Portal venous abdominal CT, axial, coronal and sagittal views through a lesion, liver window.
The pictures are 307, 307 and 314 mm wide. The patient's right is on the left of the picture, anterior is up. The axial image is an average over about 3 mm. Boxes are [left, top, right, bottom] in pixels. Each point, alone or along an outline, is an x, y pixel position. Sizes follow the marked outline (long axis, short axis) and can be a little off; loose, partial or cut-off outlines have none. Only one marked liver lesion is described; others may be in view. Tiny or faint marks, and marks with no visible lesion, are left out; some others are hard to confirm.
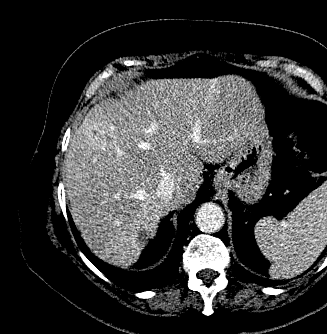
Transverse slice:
Hypoattenuating lesion in the right lobe, posteriorly, abutting the liver capsule, about 1.4 x 1.3 cm. Its attenuation is about 40 HU; the adjacent liver is about 90 HU. Its outline runs through 143,229 149,231 151,233 151,236 147,241 140,242 138,240 137,236 138,232.
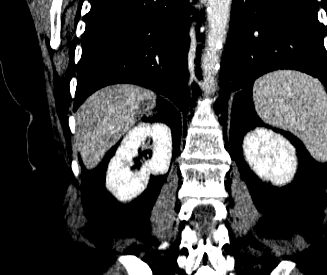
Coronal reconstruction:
1.5 x 1.2 cm. Its edge follows 143,99 149,99 151,101 151,105 149,109 146,111 140,112 138,110 138,103 139,101.
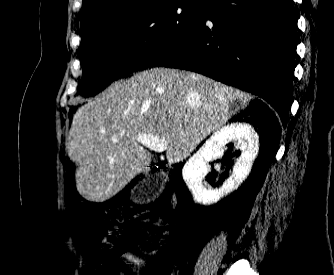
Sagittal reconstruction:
1.5 x 1.2 cm. Its edge follows 234,99 239,99 242,102 241,109 236,112 229,110 229,103.
Conclusion: The lesion spans 14 mm transverse, 13 mm anteroposterior and 13 mm craniocaudal, volume about 1.2 mL.